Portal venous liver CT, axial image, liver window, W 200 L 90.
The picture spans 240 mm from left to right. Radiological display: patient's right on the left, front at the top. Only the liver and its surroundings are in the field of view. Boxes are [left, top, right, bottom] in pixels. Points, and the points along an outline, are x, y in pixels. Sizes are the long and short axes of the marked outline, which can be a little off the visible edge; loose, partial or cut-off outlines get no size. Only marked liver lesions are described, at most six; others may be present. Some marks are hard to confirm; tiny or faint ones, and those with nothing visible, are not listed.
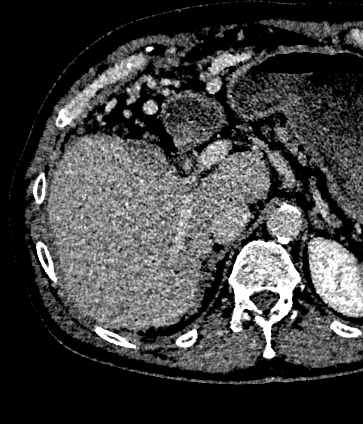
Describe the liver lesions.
No focal liver lesion is marked on this slice. The liver measures about 95 HU.